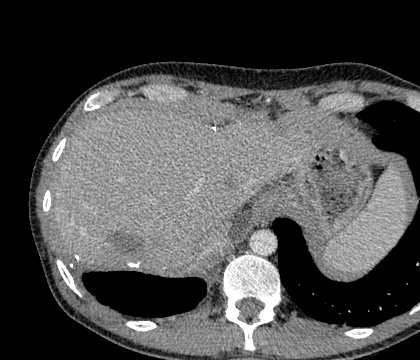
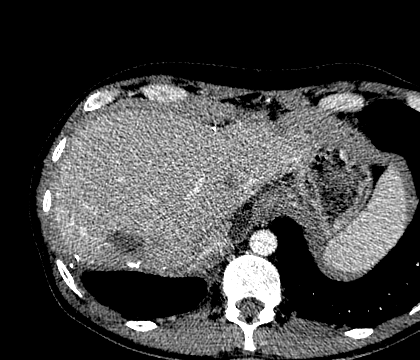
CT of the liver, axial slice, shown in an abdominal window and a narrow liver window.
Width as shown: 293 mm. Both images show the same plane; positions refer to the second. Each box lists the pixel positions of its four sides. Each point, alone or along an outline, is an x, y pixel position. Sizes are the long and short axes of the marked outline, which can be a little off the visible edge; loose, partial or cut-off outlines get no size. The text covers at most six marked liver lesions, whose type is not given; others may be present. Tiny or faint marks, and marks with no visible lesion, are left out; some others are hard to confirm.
- Findings: A hypoattenuating lesion is seen in the right liver lobe, toward the back.
- Appearance: It is hypoattenuating to the liver parenchyma by about 40 HU (45 versus 85 HU).
- Position: (128, 247).
- Impression: Hypoattenuating lesion in the right liver lobe.